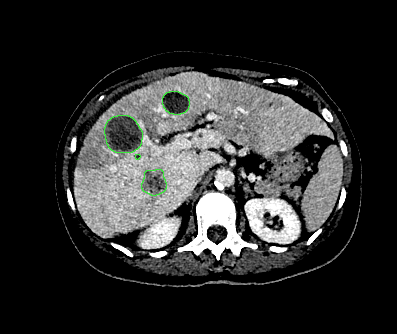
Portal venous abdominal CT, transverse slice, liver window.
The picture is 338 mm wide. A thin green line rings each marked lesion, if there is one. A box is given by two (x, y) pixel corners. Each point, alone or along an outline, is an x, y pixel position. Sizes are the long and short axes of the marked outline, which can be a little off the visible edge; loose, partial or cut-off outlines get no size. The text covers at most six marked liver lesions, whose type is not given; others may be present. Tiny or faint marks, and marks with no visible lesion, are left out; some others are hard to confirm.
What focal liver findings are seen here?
This slice shows four marked liver lesions. (1) Round hypoattenuating, poorly enhancing mass lesion, 34 x 31 mm, in the right liver lobe, at (122, 133). (2) 22 x 21 mm round hypoattenuating lesion in the right lobe, at (154, 183). (3) Hypoattenuating focal lesion, 23 x 18 mm, in the liver, at (174, 102). (4) 3 mm hypoattenuating lesion in the right hepatic lobe, at (137, 156). At this size, lesion 4 is too small to characterize.
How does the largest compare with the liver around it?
Lesion 1 is hypoattenuating to the liver parenchyma by about 55 HU (45 versus 100 HU). Its margin is well defined.